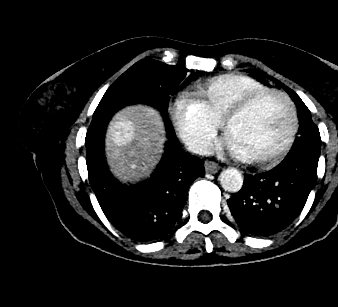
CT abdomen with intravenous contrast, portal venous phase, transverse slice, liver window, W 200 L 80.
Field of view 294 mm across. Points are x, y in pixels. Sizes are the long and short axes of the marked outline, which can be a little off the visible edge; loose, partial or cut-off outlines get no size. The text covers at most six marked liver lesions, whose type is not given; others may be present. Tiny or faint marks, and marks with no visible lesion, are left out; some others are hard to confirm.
On this image: Hyperattenuating lesion in the right liver lobe. It is hyperattenuating to the liver parenchyma by about 45 HU (135 versus 90 HU). Location on the image: (123, 131).
Conclusion: Hyperattenuating lesion in the right liver lobe.